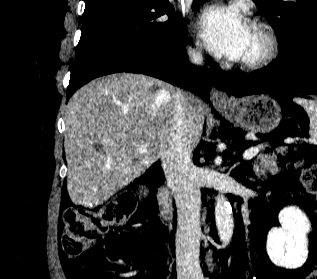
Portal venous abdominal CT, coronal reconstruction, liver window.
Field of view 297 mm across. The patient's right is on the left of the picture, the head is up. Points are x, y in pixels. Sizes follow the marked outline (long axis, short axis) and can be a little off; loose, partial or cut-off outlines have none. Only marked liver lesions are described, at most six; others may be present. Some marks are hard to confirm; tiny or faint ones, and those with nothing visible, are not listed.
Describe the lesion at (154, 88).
Hypoattenuating, poorly enhancing focal lesion in the liver, about 10 x 8 mm. It measures about 50 HU against about 95 HU in the liver around it.
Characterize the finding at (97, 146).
Hypoattenuating lesion in the right hepatic lobe, about 10 x 8 mm. It measures about 35 HU against about 95 HU in the liver around it. It is well circumscribed.